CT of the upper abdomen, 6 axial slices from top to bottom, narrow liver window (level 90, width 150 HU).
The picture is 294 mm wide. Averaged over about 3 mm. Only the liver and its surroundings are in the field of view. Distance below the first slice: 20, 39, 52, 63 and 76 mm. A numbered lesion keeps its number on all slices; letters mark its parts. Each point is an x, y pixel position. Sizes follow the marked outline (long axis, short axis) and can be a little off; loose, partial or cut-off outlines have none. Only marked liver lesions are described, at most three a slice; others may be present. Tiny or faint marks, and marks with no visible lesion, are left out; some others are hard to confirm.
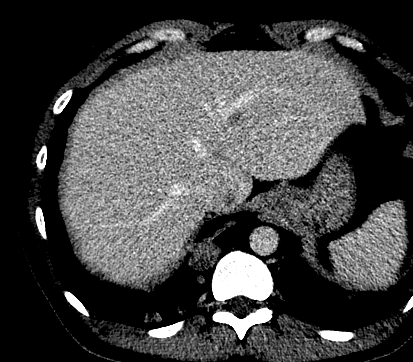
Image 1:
(1) A hypoattenuating lesion is seen in the liver; it measures about 10 by 8 mm on this slice. It is hypoattenuating to the liver parenchyma by about 35 HU (60 versus 95 HU). Position: (229, 199).
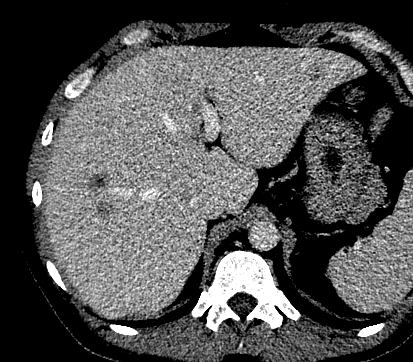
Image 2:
Three focal liver lesions are marked on this slice. (2) Hypoattenuating focal lesion, 15 by 12 mm, in the right hepatic lobe, at (96, 182). (3) Hypoattenuating lesion, 12 by 12 mm, in the right liver lobe, at (104, 209). (4) Hypoattenuating lesion, in the left liver lobe, at (317, 75). Lesion 2's attenuation is about 60 HU; the adjacent liver is about 100 HU.
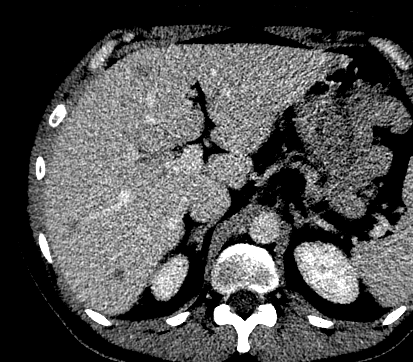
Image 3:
This slice shows at least two marked liver lesions. (5) 9 mm hypoattenuating lesion in the right liver lobe, posteriorly, at (119, 274). (6) Hypoattenuating lesion, in the right hepatic lobe, at (73, 225). This slice passes near its lower end. Lesion 5 is too small to characterize.
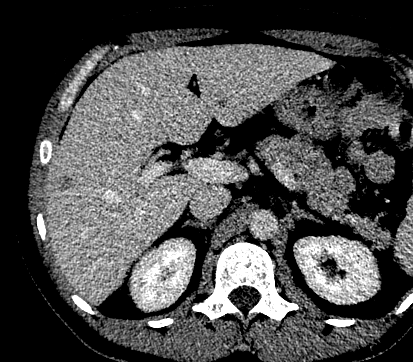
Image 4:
Two focal liver lesions are marked on this slice. (7) Hypoattenuating lesion, 11 by 10 mm, in the right liver lobe, at (65, 182). (8) 7 mm hypoattenuating lesion in the left lobe, at (221, 102). Lesion 7 is hypoattenuating to the liver parenchyma by about 25 HU (75 versus 100 HU).
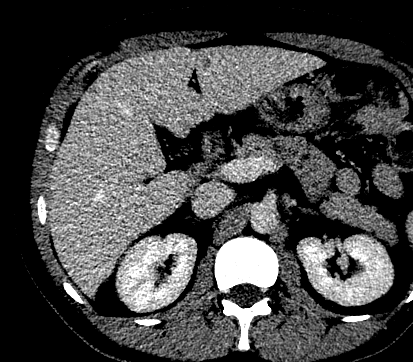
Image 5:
(9) This slice shows a hypoattenuating lesion in the left hepatic lobe, about 6 mm. At this size it is too small to characterize. Position: (206, 62).
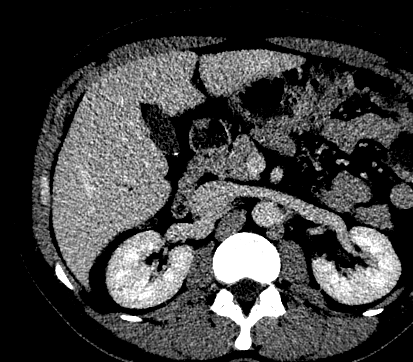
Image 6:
No liver lesion is outlined on this slice. Liver attenuation is about 100 HU.
Conclusion: The scan holds more than 15 marked liver lesions in both lobes. The largest has a longest axial diameter of 15 mm over all slices, spans 16 mm from top to bottom and holds about 1.3 mL.